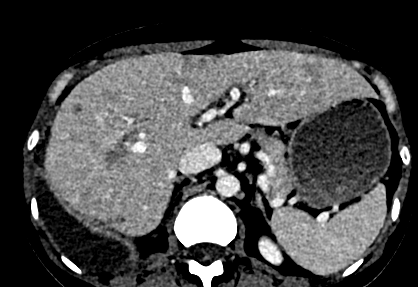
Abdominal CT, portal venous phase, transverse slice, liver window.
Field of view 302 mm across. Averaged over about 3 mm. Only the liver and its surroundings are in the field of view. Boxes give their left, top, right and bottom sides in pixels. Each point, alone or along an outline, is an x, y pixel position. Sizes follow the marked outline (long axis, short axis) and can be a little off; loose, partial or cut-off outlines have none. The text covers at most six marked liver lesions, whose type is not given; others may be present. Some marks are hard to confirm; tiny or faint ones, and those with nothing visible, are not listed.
{"findings": "This slice shows two marked liver lesions. (1) Hypoattenuating focal lesion in the right lobe, at (113, 155). (2) Hypoattenuating focal lesion, 7 mm, in the right lobe, within left=73, top=104, right=81, bottom=112. Lesion 2 is too small to characterize.", "impression": "Multiple liver lesions in the right lobe."}